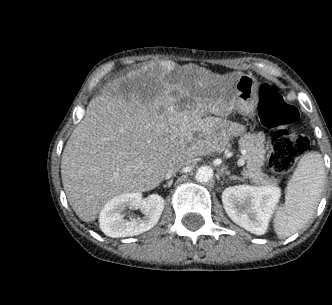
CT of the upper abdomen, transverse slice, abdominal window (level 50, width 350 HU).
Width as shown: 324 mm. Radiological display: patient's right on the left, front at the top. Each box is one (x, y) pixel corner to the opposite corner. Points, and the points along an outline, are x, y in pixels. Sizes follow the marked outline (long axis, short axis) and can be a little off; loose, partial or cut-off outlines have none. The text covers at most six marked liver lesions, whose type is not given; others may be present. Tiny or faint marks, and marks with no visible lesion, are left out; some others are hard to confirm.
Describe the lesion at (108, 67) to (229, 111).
Lobulated hypoattenuating lesion mainly in the left lobe, about 119 x 41 mm overall. Its attenuation is about 50 HU; the adjacent liver is about 85 HU. It may consist of adjoining lesions.
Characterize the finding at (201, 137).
Hypoattenuating lesion in the liver. It is hypoattenuating to the liver parenchyma by about 25 HU (65 versus 90 HU).